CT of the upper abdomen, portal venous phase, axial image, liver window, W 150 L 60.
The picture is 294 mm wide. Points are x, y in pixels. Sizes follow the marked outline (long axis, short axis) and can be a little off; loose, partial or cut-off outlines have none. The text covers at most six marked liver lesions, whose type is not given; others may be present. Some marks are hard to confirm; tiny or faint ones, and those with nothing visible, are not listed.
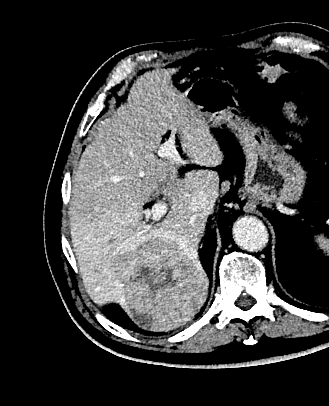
Description: There is a rounded hypoattenuating lesion in the right hepatic lobe, abutting the liver capsule, measuring about 90 x 81 mm. It is hypoattenuating to the liver parenchyma by about 25 HU (75 versus 100 HU).
IMPRESSION: Rounded hypoattenuating lesion in the right hepatic lobe, 9.0 cm on this slice.